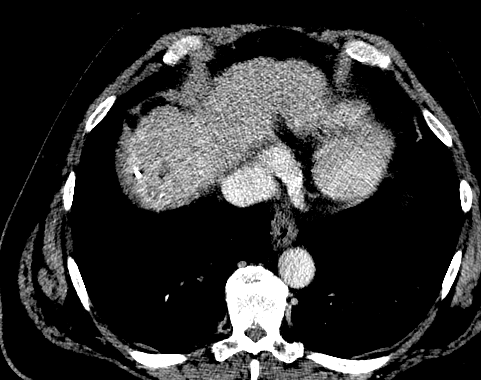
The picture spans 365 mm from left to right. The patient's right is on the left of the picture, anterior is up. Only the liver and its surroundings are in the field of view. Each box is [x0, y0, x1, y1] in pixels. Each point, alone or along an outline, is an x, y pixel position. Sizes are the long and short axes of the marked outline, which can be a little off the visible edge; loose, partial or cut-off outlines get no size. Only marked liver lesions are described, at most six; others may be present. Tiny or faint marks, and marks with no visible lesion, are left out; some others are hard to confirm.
CT of the upper abdomen with intravenous contrast, portal venous phase, axial image, liver window.
- Findings: This slice shows an ovoid hypoattenuating focal lesion in the liver, about 1.2 x 0.8 cm.
- Appearance: It is hypoattenuating to the liver parenchyma by about 30 HU (40 versus 70 HU).
- Position: Its outline runs through 163,163 168,166 169,172 165,176 160,177 159,169.
- Impression: Ovoid hypoattenuating focal lesion in the liver, 1.2 cm on this slice.